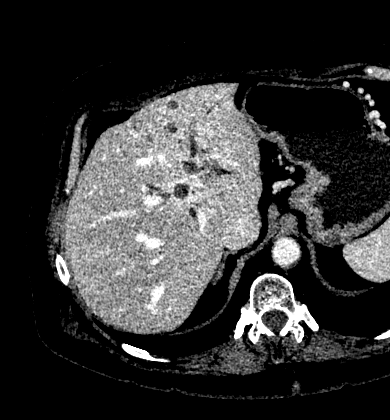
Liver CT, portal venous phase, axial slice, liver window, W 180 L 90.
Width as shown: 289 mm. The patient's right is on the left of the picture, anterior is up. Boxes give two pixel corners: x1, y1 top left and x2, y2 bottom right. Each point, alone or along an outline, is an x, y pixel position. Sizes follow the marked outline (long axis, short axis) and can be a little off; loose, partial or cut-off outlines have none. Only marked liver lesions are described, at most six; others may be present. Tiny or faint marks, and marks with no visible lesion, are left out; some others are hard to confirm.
On this image: This slice shows at least three marked liver lesions. (1) 1.0 x 1.0 cm rounded hypoattenuating focal lesion in the right lobe, within x1=175 y1=184 x2=187 y2=196. (2) 0.8 x 0.6 cm hypoattenuating focal lesion in the liver, within x1=167 y1=124 x2=176 y2=132. (3) Hypoattenuating lesion, 0.8 x 0.6 cm, in the liver, within x1=168 y1=100 x2=177 y2=108. At this size, lesions 2 and 3 are too small to characterize. Lesion 1 measures about 40 HU against about 130 HU in the liver around it. It is well circumscribed.
Summary: Multiple liver lesions, up to 1.0 cm here. All are hypoattenuating to the liver.